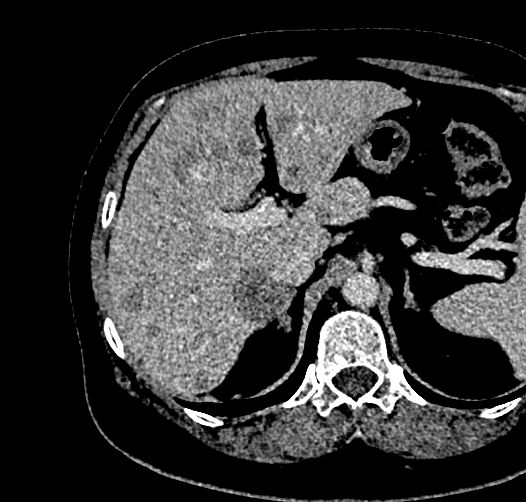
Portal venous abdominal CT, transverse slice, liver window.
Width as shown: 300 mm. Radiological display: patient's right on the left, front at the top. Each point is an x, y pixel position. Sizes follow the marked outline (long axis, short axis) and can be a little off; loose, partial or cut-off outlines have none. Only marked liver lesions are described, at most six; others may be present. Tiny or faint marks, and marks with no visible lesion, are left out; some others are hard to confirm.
This slice shows at least seven marked liver lesions. (1) Round hypoattenuating mass lesion, 35 x 32 mm, mostly in the right hepatic lobe, at (258, 297). (2) Oval hypoattenuating lesion, 16 x 12 mm, in the right hepatic lobe, at (133, 299). (3) Faintly hypoattenuating lesion in the right hepatic lobe, at (192, 153). (4) Hypoattenuating lesion, in the left liver lobe, at (280, 125). (5) Hypoattenuating lesion in the liver, at (247, 147). This slice passes near its lower end. (6) 8 mm hypoattenuating focal lesion in the liver, at (292, 172). At this size, lesion 6 is too small to characterize. Lesion 1's attenuation is about 55 HU; the adjacent liver is about 80 HU.